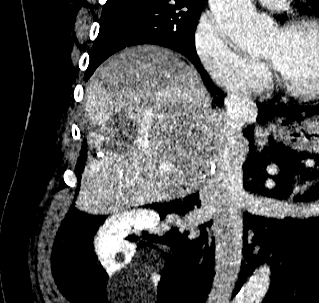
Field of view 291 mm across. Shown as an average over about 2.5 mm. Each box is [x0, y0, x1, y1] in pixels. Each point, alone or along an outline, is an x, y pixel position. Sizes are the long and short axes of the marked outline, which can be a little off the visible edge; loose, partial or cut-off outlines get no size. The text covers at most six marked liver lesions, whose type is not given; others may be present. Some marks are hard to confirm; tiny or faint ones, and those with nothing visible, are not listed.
CT of the liver, coronal reconstruction, liver window, W 160 L 60.
Findings: This plane shows an ovoid hypoattenuating mass lesion in the right hepatic lobe, about 4.1 x 2.9 cm. It is hypoattenuating to the liver parenchyma by about 35 HU (45 versus 80 HU). Its outline runs through 121,111 124,112 136,125 135,137 133,139 129,149 124,154 117,154 116,152 104,152 101,149 101,143 105,138 104,134 105,130 107,128 106,124 112,114.
Impression: Ovoid hypoattenuating mass lesion in the right hepatic lobe, 4.1 cm on this plane.